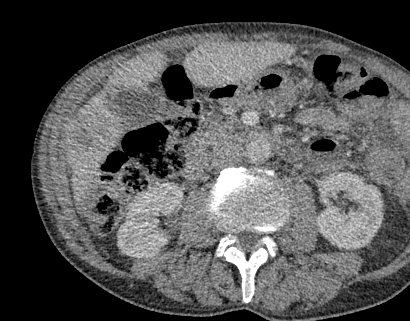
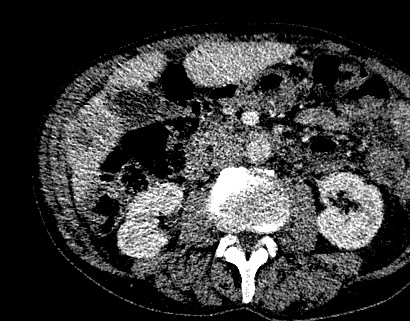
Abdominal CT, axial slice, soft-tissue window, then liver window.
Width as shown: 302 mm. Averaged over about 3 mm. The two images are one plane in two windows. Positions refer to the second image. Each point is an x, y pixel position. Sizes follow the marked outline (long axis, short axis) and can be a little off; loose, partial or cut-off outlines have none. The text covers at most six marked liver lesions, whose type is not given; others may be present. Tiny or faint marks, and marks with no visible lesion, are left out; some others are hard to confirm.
There is a hypoattenuating focal lesion in the right hepatic lobe. It is larger on the slices above. It is hypoattenuating to the liver parenchyma by about 20 HU (55 versus 75 HU). It lies at (84, 136).